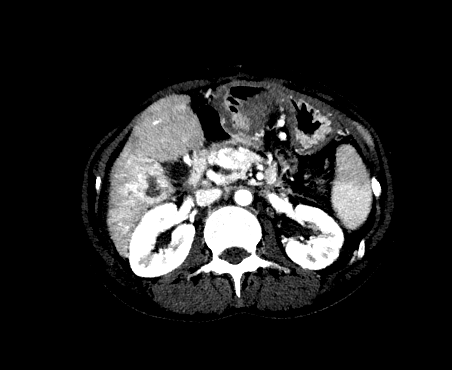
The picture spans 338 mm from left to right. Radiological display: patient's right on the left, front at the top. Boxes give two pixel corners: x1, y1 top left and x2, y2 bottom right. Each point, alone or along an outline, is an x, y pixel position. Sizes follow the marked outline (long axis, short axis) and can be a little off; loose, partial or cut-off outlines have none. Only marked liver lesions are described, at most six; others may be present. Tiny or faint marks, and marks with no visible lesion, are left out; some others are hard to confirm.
CT of the liver, transverse slice, narrow liver window (level 120, width 200 HU).
A round hypoattenuating lesion is seen in the right hepatic lobe. It is larger on the slices above. It measures about 85 HU against about 170 HU in the liver around it. It is well defined. Location on the image: (154, 189).